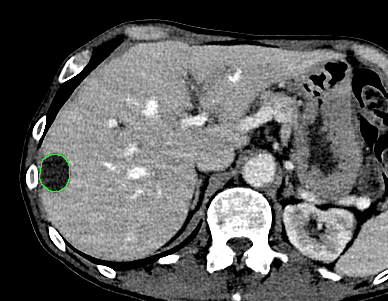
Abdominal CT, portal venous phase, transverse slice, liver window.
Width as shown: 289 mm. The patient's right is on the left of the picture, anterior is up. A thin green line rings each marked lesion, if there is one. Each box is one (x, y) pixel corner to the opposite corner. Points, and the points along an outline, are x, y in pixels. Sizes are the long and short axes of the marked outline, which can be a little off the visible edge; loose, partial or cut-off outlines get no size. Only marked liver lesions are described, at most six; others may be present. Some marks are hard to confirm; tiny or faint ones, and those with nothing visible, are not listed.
- Findings: A hypoattenuating focal lesion is seen in the right hepatic lobe; it measures about 2.7 x 2.2 cm on this slice.
- Appearance: Its attenuation is about 15 HU; the adjacent liver is about 110 HU. It is well circumscribed.
- Impression: Hypoattenuating focal lesion, 2.7 cm, in the right hepatic lobe.